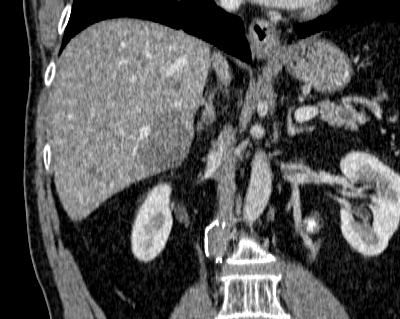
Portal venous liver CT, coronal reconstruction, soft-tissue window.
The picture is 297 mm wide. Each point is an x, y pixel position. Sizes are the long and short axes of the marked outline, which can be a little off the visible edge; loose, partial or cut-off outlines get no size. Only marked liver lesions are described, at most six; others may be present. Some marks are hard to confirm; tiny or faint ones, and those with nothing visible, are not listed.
On this image: This plane shows three marked liver lesions. (1) Oval hypoattenuating, poorly enhancing mass lesion, 5.0 x 3.5 cm, in the right hepatic lobe, at (164, 146). (2) Hypoattenuating, poorly enhancing lesion in the right lobe, at (173, 83). This plane passes near its edge. (3) Hypoattenuating focal lesion, 0.5 cm, in the right liver lobe, at (91, 170). At this size, lesion 3 is too small to characterize. Lesion 1 is hypoattenuating to the liver parenchyma by about 35 HU (50 versus 85 HU).
Summary: Three liver lesions in the right lobe, the largest 5.0 cm on this plane. All are hypoattenuating to the liver.